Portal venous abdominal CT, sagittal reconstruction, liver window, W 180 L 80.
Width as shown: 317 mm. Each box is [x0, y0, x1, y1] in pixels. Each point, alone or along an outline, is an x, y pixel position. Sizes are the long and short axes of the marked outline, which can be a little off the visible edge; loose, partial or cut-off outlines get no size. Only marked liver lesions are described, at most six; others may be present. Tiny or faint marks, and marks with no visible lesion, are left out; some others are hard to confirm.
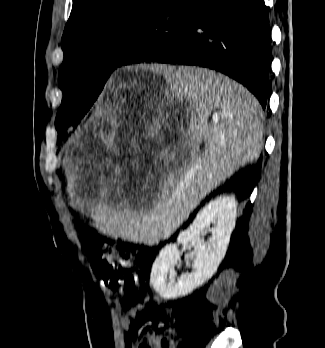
- Findings: There is a large poorly enhancing, hypoattenuating mass lesion mainly in the right lobe, subcapsular.
- Appearance: It measures about 40 HU against about 85 HU in the liver around it.
- Position: It lies at (142, 137).
- Impression: Large poorly enhancing, hypoattenuating mass lesion mainly in the right lobe.